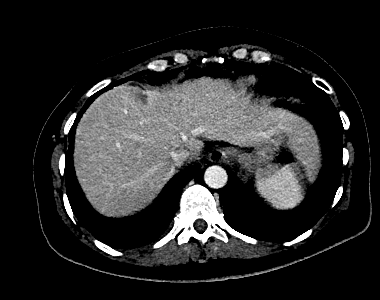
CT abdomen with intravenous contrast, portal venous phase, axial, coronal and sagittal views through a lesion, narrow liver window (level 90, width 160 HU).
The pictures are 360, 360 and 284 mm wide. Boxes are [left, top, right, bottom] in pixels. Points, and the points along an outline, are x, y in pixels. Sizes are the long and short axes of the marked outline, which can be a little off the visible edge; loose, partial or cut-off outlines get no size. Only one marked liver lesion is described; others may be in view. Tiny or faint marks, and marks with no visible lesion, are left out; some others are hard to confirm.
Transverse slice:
This slice shows a hypoattenuating focal lesion in the liver, about 15 by 12 mm. It measures about 70 HU against about 105 HU in the liver around it. Location on the image: [134, 90, 147, 103].
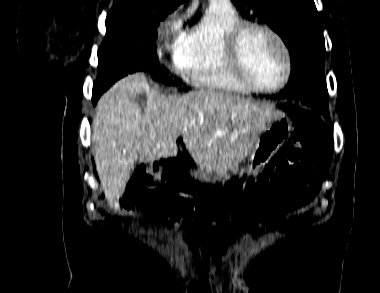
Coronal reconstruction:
16 by 12 mm. Position: [134, 93, 146, 107].
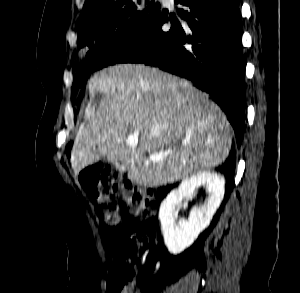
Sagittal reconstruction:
16 by 11 mm. It lies within [90, 93, 103, 107].
Impression: The lesion has a longest axial diameter of 15 mm over all slices, spans 14 mm from top to bottom and holds about 1.2 mL.